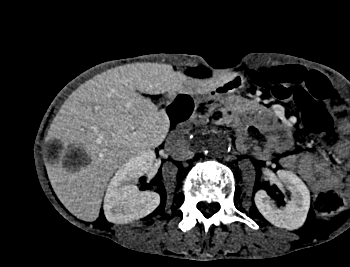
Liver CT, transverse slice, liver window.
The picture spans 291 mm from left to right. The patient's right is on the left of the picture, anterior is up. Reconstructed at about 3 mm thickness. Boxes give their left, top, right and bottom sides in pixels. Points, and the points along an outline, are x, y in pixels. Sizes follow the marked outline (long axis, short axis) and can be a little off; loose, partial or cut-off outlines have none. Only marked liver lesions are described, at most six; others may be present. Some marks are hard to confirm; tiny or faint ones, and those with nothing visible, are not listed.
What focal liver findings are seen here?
Hypoattenuating lesion in the right hepatic lobe, about 4.2 x 2.4 cm.
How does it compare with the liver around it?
Its attenuation is about 55 HU; the adjacent liver is about 95 HU.
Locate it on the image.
Location on the image: left=41, top=139, right=90, bottom=172.